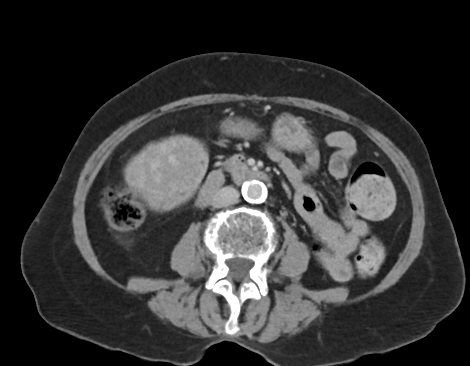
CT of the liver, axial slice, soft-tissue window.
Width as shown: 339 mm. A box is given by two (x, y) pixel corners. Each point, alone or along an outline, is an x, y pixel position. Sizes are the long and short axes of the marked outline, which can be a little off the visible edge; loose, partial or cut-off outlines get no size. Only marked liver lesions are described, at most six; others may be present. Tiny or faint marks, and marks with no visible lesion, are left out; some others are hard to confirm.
On this image: There is a lesion mainly in the right lobe, abutting the liver capsule. This slice passes near its lower end. Position: (166, 172).
Conclusion: Lesion mainly in the right lobe on this slice.